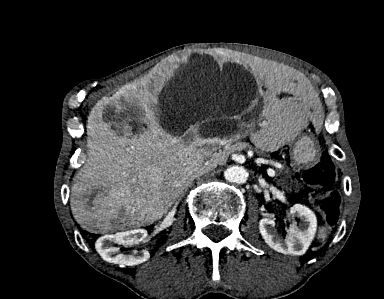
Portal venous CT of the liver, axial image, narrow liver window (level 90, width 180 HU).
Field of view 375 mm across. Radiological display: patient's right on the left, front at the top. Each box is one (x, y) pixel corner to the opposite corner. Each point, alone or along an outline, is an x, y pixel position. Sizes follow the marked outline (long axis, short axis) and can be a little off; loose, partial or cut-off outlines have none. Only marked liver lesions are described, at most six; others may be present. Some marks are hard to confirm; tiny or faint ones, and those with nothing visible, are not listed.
FINDINGS: Three marked liver lesions are seen on this slice. (1) Hypoattenuating lesion, 11.5 x 9.4 cm, mainly in the left lobe, within (150, 51) to (262, 144). (2) Hypoattenuating mass, 4.8 x 4.2 cm, mostly in the right hepatic lobe, within (102, 93) to (148, 136). (3) Hypoattenuating focal lesion, in the right hepatic lobe, at (91, 200). Lesion 1's attenuation is about 35 HU; the adjacent liver is about 95 HU. It is partially enhancing, ranging from about 25 to 90 HU.
IMPRESSION: Three liver lesions in both lobes, the largest 11.5 cm on this slice. All are hypoattenuating to the liver.